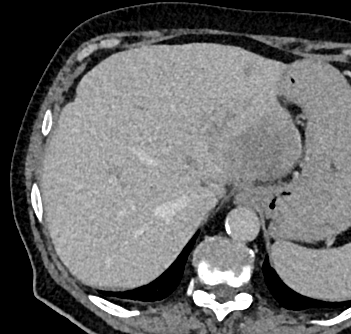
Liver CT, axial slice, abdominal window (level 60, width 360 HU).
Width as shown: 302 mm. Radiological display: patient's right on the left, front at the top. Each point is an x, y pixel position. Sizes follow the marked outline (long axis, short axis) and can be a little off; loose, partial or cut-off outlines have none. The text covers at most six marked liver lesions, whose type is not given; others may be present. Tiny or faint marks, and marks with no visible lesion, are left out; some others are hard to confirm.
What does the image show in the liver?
This slice shows at least four marked liver lesions. (1) Large hypoattenuating mass in the left liver lobe, at (261, 145). (2) 1.1 x 0.8 cm oval hypoattenuating focal lesion in the left lobe, at (248, 69). (3) Hypoattenuating lesion, in the liver, at (189, 161). This slice passes near its upper end. (4) Hypoattenuating lesion, in the liver, at (138, 108). It is larger on the slices above.
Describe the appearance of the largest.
Lesion 1 is hypoattenuating to the liver parenchyma by about 25 HU (75 versus 100 HU).